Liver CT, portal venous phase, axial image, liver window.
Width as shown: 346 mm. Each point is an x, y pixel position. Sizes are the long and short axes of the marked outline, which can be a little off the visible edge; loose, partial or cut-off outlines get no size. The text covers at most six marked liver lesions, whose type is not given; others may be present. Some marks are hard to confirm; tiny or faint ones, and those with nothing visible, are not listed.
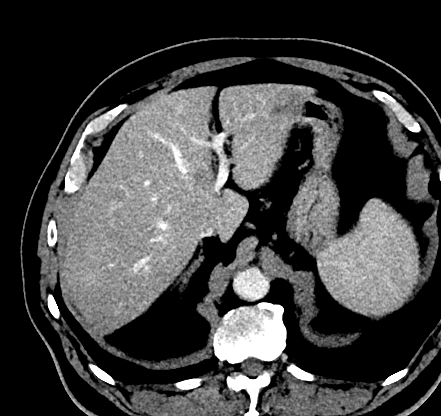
Description: This slice shows two marked liver lesions. (1) Hypoattenuating lesion, in the left lobe, at (281, 111). (2) Round hypoattenuating focal lesion in the left hepatic lobe, at (201, 176). It is larger on the slices above. Lesion 1 measures about 50 HU against about 75 HU in the liver around it.
Impression: Multiple liver lesions in the left lobe.